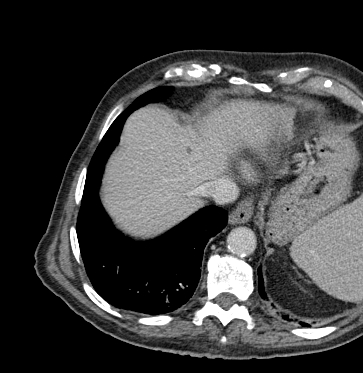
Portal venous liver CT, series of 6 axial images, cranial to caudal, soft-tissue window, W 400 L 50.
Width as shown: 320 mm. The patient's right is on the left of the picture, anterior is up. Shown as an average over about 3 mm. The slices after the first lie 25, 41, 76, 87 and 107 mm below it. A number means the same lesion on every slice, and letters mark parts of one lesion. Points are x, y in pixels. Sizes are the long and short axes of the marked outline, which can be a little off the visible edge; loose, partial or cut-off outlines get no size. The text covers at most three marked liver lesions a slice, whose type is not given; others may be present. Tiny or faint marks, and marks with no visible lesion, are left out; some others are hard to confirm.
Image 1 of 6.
(1) There is a hypoattenuating lesion in the liver, measuring about 6 mm. At this size it is too small to characterize. Location on the image: (188, 149).
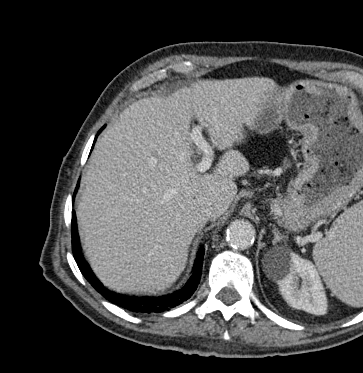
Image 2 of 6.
No focal liver lesion is marked on this slice. Liver attenuation is about 100 HU.
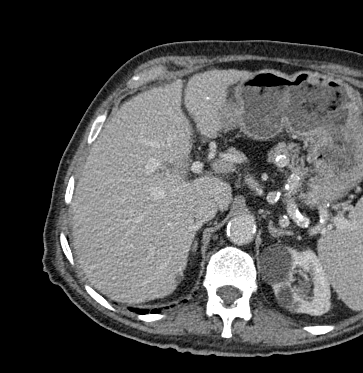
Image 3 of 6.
(2) There is a hypoattenuating focal lesion in the right lobe, toward the back, measuring about 3 mm. It is too small to characterize. Location on the image: (177, 277).
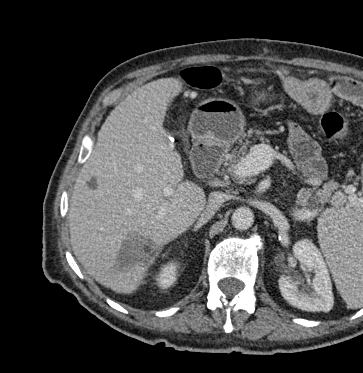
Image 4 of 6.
Two marked liver lesions are seen on this slice. (3) Hypoattenuating, poorly enhancing mass, 38 x 32 mm, in the right lobe, toward the back, at (135, 249). (4) Round hypoattenuating lesion, 11 x 10 mm, in the right lobe, at (92, 183). Lesion 3 is hypoattenuating to the liver parenchyma by about 55 HU (35 versus 90 HU).
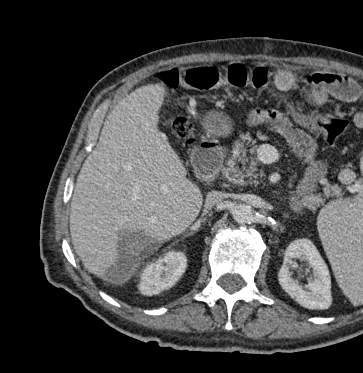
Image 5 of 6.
(3) This slice shows a hypoattenuating, poorly enhancing mass lesion in the right hepatic lobe, toward the back. It measures about 35 HU against about 95 HU in the liver around it. Position: (132, 245).
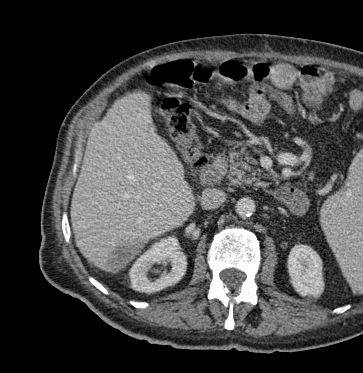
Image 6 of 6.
(3) There is a hypoattenuating, poorly enhancing mass in the right lobe, posteriorly, abutting the liver capsule, measuring about 33 x 17 mm. It is hypoattenuating to the liver parenchyma by about 50 HU (45 versus 95 HU).
Summary: Four marked liver lesions are seen on these slices.